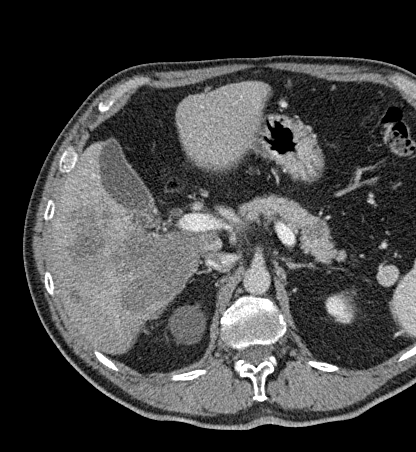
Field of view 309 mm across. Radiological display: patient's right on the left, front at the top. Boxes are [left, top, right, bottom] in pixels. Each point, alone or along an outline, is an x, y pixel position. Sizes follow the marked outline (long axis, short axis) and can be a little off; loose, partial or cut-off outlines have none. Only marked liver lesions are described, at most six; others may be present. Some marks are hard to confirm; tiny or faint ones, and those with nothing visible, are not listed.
CT of the liver with intravenous contrast, portal venous phase, axial image, abdominal window (level 40, width 400 HU).
There are three marked areas on this slice; they are parts of two liver lesions. (1a) Poorly enhancing, hypoattenuating part, 64 by 58 mm, mostly in the right hepatic lobe, abutting the liver capsule, within [108, 229, 192, 312]. (1b) Hypoattenuating part, in the right hepatic lobe, at (90, 229). (2) 10 by 8 mm oval hypoattenuating lesion in the right liver lobe, toward the back, within [70, 290, 81, 302]. Part 1a measures about 45 HU against about 80 HU in the liver around it.